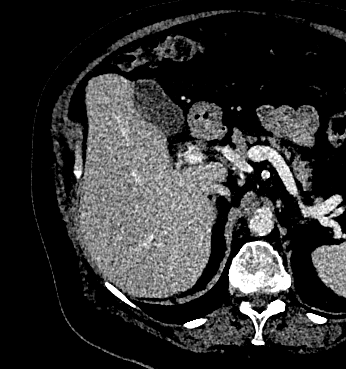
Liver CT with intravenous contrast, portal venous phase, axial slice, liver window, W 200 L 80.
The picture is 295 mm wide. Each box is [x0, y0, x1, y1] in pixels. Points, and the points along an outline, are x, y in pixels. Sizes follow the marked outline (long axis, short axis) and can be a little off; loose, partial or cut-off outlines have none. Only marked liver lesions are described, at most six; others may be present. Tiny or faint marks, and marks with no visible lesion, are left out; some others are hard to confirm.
No liver lesion is outlined on this slice. Liver attenuation is about 90 HU.